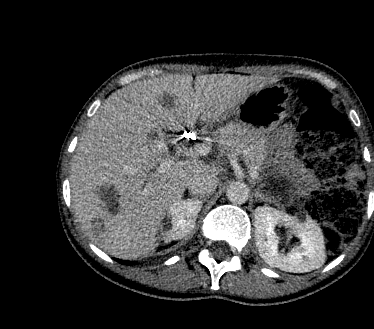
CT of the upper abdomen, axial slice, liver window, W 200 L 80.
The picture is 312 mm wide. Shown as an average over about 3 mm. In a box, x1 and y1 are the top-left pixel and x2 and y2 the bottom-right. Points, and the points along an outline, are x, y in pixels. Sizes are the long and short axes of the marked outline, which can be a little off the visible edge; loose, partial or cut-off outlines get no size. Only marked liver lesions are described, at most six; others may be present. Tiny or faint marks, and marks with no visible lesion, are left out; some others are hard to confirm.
Four focal liver lesions are marked on this slice. (1) 26 by 18 mm ovoid hypoattenuating lesion in the right lobe, within x1=96 y1=185 x2=120 y2=214. (2) 14 by 13 mm hypoattenuating focal lesion in the liver, within x1=159 y1=92 x2=174 y2=108. (3) Hypoattenuating lesion, in the right liver lobe, toward the back, at (98, 226). This slice passes near its upper end. (4) 10 by 9 mm rounded hypoattenuating lesion in the liver, within x1=147 y1=131 x2=158 y2=141. Lesion 1's attenuation is about 40 HU; the adjacent liver is about 90 HU.